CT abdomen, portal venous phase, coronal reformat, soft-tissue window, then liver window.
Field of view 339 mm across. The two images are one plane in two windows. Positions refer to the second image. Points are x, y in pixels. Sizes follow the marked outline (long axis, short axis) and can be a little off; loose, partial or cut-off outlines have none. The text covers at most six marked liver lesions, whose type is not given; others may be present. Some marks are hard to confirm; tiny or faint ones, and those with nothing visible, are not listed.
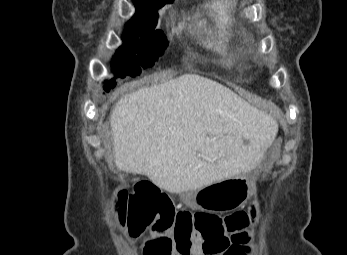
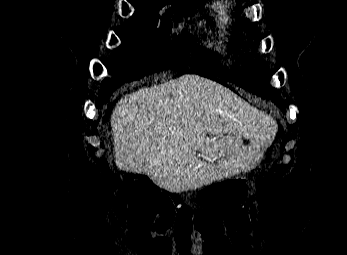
FINDINGS: This plane shows a hypoattenuating focal lesion in the left hepatic lobe, about 8 by 6 mm. It is too small to characterize. Location on the image: (246, 141).
IMPRESSION: Hypoattenuating focal lesion, 8 mm, in the left hepatic lobe.